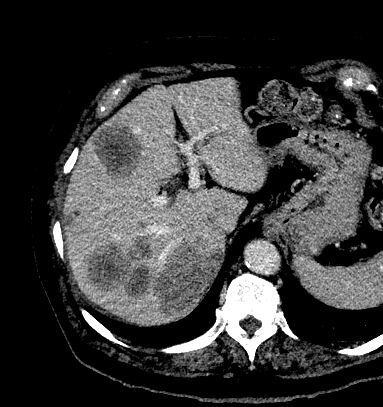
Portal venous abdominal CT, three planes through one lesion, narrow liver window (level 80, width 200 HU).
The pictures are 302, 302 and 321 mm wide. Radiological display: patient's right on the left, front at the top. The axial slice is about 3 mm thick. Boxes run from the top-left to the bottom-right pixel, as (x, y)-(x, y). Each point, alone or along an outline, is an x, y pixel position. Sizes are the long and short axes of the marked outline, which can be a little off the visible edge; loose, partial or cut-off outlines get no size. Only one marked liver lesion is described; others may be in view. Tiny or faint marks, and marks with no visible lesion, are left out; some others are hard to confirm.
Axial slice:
Hypoattenuating, poorly enhancing mass lesion in the right liver lobe, anteriorly, about 44 x 35 mm. It is hypoattenuating to the liver parenchyma by about 45 HU (50 versus 95 HU). Location on the image: (92, 124)-(141, 177).
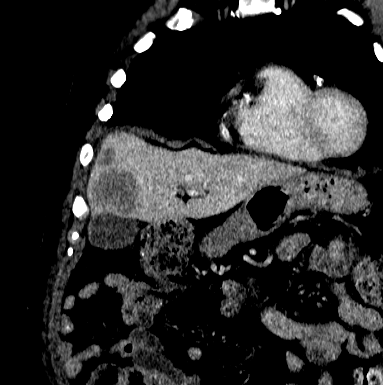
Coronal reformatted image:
55 x 38 mm. Position: (92, 148)-(139, 214).
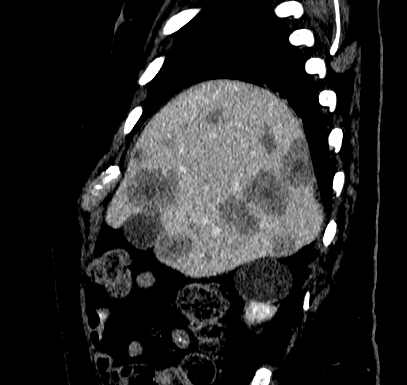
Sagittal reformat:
55 x 44 mm overall. It lies within (124, 150)-(178, 216).
IMPRESSION: The lesion is 3.9 x 4.3 x 5.4 cm in extent (transverse x anteroposterior x craniocaudal), about 34 mL.